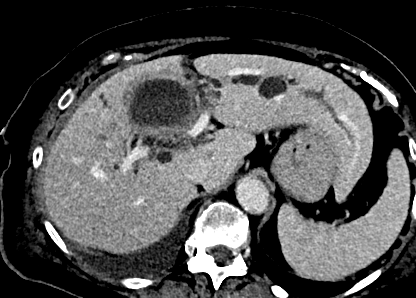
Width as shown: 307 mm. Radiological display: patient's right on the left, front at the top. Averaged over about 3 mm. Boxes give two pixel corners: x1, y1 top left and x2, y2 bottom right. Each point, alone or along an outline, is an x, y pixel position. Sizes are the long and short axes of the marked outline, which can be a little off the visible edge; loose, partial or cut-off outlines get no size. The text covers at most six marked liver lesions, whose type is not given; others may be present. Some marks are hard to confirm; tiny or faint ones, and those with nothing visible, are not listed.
Portal venous CT of the liver, axial image, narrow liver window (level 70, width 180 HU).
FINDINGS: Three focal liver lesions are marked on this slice. (1) 49 x 35 mm hypoattenuating lesion in the liver, within x1=128 y1=81 x2=191 y2=126. (2) Ovoid hypoattenuating focal lesion, 21 x 15 mm, in the left lobe, within x1=259 y1=76 x2=286 y2=98. (3) 12 x 10 mm round hypoattenuating lesion in the liver, within x1=156 y1=149 x2=171 y2=162. Lesion 1 measures about 15 HU against about 75 HU in the liver around it.
Conclusion: Multiple liver lesions, up to 4.9 cm here. All are hypoattenuating to the liver.